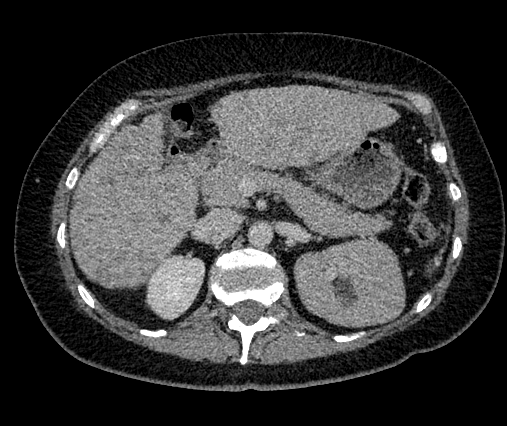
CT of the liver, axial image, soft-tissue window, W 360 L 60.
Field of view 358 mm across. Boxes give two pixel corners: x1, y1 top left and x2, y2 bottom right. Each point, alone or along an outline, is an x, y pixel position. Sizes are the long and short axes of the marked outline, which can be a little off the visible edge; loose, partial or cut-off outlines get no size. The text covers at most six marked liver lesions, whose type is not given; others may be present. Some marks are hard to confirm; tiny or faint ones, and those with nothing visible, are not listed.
FINDINGS: This slice shows two marked liver lesions. (1) Hypoattenuating focal lesion, in the right hepatic lobe, toward the back, subcapsular, at (103, 275). (2) 9 by 7 mm hypoattenuating lesion in the right liver lobe, within x1=158 y1=214 x2=169 y2=223. Lesion 1's attenuation is about 55 HU; the adjacent liver is about 80 HU.
Conclusion: Multiple liver lesions in the right lobe.